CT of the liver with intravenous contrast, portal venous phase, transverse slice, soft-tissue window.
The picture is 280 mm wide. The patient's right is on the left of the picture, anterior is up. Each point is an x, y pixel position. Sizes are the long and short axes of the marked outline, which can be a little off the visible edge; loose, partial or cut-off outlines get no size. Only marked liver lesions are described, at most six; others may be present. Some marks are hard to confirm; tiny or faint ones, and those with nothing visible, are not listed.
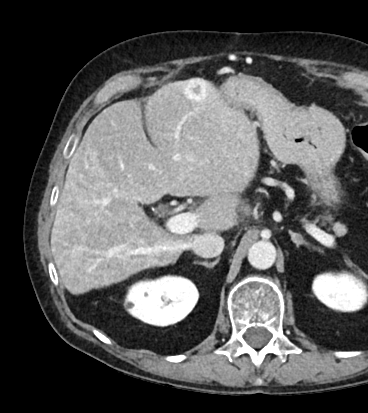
Rounded hyperattenuating lesion in the left hepatic lobe, abutting the liver capsule, about 1.6 x 1.5 cm. Its attenuation is about 180 HU; the adjacent liver is about 130 HU.